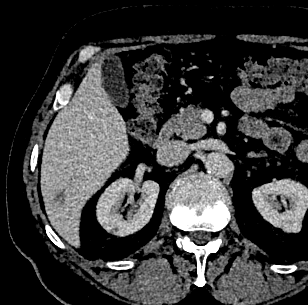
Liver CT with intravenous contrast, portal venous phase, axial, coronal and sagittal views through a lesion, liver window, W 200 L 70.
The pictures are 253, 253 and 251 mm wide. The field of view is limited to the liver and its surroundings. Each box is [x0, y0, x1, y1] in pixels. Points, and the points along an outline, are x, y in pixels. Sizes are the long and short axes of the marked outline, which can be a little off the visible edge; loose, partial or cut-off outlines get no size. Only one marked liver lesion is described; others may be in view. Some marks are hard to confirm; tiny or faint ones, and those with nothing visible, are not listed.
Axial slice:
This slice shows a hypoattenuating, poorly enhancing lesion in the right hepatic lobe. Its attenuation is about 55 HU; the adjacent liver is about 90 HU. Location on the image: (59, 199).
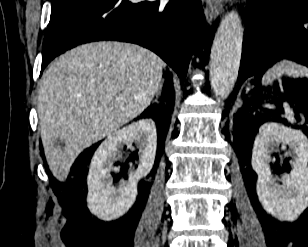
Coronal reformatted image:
Location on the image: (58, 145).
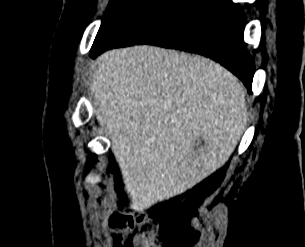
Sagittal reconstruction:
It lies at (200, 145).
IMPRESSION: Hypoattenuating, poorly enhancing lesion in the right hepatic lobe.